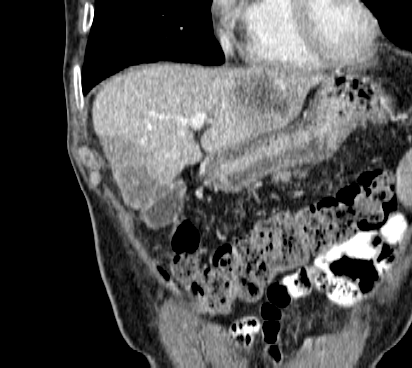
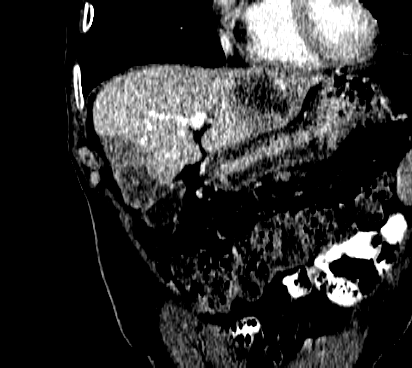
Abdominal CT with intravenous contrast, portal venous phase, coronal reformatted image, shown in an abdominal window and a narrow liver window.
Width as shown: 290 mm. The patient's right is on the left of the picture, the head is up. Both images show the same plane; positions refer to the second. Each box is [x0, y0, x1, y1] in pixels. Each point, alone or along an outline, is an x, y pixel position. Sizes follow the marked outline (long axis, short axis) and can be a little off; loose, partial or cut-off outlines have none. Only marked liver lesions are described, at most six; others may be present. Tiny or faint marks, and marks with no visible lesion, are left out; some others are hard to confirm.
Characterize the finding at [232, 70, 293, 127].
Hypoattenuating lesion in the left lobe, about 4.5 x 3.4 cm. It measures about 55 HU against about 110 HU in the liver around it. It enhances only in part, measuring from about 15 to 100 HU.
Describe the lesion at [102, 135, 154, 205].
Hypoattenuating mass in the right liver lobe, subcapsular, about 5.7 x 2.5 cm. It is hypoattenuating to the liver parenchyma by about 50 HU (70 versus 120 HU).